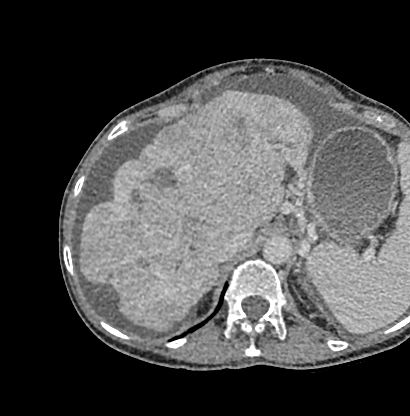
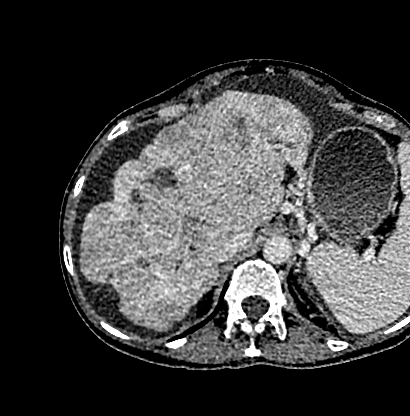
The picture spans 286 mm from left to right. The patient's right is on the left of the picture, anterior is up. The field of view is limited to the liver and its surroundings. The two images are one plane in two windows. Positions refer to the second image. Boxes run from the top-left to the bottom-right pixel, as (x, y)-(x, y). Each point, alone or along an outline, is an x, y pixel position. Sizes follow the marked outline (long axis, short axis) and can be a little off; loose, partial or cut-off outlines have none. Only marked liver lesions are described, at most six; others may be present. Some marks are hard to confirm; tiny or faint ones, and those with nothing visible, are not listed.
Portal venous liver CT, axial slice, soft-tissue window, then liver window.
At least four marked liver lesions are seen on this slice. (1) Hypoattenuating mass lesion, mostly in the right hepatic lobe, at (162, 179). (2) Hypoattenuating lesion in the left hepatic lobe, at (237, 131). (3) Mildly hypoattenuating lesion in the liver, at (167, 138). (4) Hypoattenuating lesion in the right hepatic lobe, posteriorly, at (119, 275). It is larger on the slices below. Lesion 1's attenuation is about 55 HU; the adjacent liver is about 105 HU. It is partially enhancing, ranging from about 20 to 105 HU. It could be a cluster of lesions or two adjacent lesions that have merged.